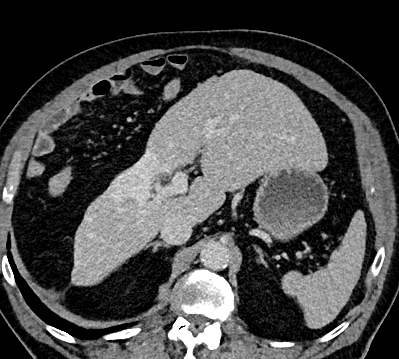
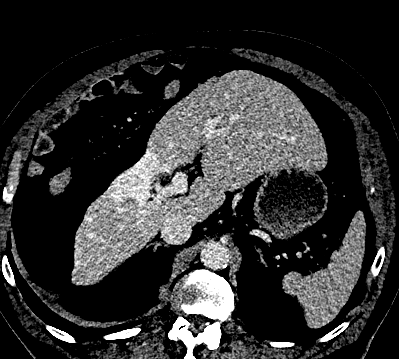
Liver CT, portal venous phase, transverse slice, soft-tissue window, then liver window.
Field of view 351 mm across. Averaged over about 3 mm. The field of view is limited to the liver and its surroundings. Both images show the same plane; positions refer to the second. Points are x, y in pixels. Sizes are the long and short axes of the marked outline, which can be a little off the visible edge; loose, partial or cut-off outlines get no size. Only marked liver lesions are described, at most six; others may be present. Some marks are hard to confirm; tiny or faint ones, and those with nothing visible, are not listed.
Findings: This slice shows a hyperattenuating mass lesion in the liver. It is larger on the slices above. It is hyperattenuating to the liver parenchyma by about 25 HU (145 versus 120 HU). It lies at (129, 188).
IMPRESSION: Hyperattenuating mass lesion in the liver.